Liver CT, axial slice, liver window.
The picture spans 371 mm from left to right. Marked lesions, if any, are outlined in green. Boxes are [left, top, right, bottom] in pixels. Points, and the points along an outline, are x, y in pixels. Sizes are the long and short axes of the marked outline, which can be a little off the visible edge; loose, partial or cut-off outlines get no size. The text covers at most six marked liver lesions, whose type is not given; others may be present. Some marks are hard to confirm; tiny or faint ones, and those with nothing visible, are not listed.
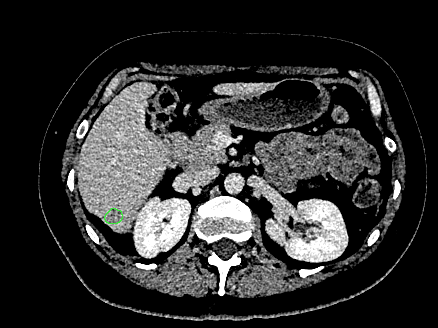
There is a rounded mildly hypoattenuating lesion in the right liver lobe, posteriorly, measuring about 14 by 12 mm. It is hypoattenuating to the liver parenchyma by about 15 HU (70 versus 85 HU).